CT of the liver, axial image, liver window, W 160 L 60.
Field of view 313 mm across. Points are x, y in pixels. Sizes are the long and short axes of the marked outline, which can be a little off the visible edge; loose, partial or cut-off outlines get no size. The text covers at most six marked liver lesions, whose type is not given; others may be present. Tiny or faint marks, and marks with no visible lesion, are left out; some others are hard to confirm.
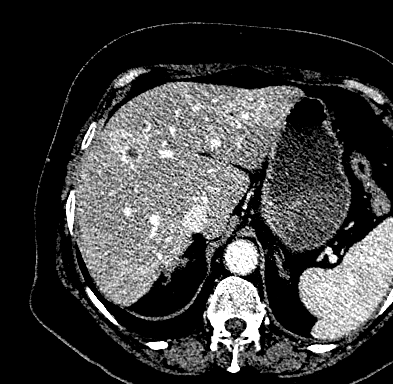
This slice shows two marked areas that join into one lesion outside it. (1a) 10 by 9 mm hypoattenuating part in the liver, at (132, 151). (1b) Hypoattenuating part, in the liver, at (123, 141). Part 1a is hypoattenuating to the liver parenchyma by about 55 HU (30 versus 85 HU). It is well defined.